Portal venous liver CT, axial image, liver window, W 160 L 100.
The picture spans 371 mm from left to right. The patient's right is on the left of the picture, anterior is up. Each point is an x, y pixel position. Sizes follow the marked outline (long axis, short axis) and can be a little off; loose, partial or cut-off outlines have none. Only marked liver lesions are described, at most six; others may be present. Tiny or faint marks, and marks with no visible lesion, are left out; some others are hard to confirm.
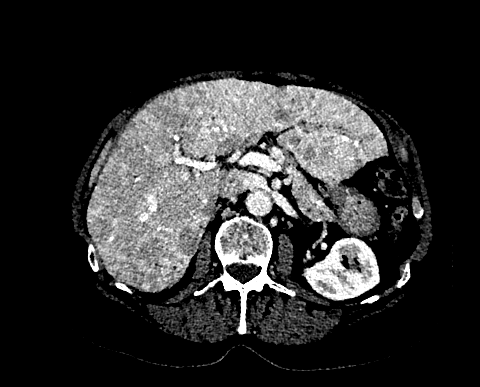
Findings: This slice shows at least four marked areas, which belong to at least three liver lesions. (1a) 2.1 x 1.7 cm hypoattenuating part mostly in the right hepatic lobe, at (189, 238). (1b) Mildly hypoattenuating part in the right liver lobe, posteriorly, at (150, 253). (2) Ovoid hypoattenuating lesion, 1.3 x 0.9 cm, in the left lobe, at (283, 115). (3) Hypoattenuating lesion, 1.1 x 0.9 cm, in the left lobe, at (309, 153). Part 1a's attenuation is about 95 HU; the adjacent liver is about 125 HU.
Conclusion: Multiple liver lesions in both lobes. All are hypoattenuating to the liver.